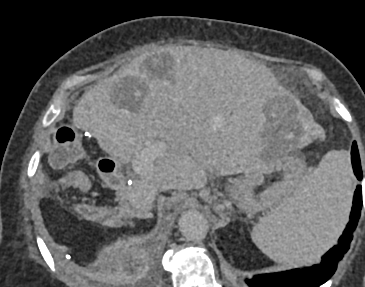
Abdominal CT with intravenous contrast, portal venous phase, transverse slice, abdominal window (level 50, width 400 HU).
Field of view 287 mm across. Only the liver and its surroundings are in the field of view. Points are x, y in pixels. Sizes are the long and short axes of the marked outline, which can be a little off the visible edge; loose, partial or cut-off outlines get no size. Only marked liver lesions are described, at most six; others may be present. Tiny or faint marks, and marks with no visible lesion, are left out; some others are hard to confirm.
- Findings: Three marked liver lesions are seen on this slice. (1) 5.6 x 3.5 cm poorly enhancing, hypoattenuating lesion in the liver, at (281, 137). (2) Round hypoattenuating, poorly enhancing mass lesion, 3.2 x 3.0 cm, in the liver, at (129, 92). (3) Rounded hypoattenuating, poorly enhancing focal lesion, 2.8 x 2.4 cm, in the liver, at (160, 66).
- Appearance: Lesion 1's attenuation is about 50 HU; the adjacent liver is about 80 HU.
- Impression: Multiple liver lesions, up to 5.6 cm here. All are hypoattenuating to the liver.